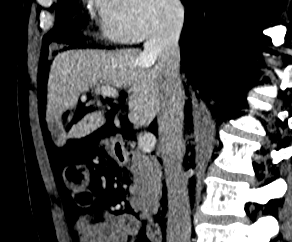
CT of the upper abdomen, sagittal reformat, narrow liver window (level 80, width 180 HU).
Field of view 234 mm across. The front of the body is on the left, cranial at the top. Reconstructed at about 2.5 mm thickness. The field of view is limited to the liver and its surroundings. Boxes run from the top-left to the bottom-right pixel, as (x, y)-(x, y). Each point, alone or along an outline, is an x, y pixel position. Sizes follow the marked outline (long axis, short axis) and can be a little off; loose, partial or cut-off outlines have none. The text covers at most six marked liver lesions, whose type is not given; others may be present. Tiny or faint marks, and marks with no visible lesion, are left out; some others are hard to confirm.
There is a hypoattenuating focal lesion in the left hepatic lobe, measuring about 14 by 10 mm. Its attenuation is about 50 HU; the adjacent liver is about 90 HU. Its bounding box is (48, 122)-(61, 138).